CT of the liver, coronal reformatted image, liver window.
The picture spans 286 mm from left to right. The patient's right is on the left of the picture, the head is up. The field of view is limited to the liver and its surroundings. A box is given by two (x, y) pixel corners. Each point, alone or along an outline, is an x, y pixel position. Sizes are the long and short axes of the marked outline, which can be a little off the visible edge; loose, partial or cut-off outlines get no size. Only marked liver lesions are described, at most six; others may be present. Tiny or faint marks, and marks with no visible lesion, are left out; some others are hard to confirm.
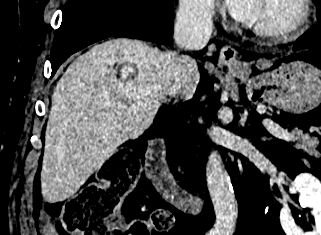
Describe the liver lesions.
Hypoattenuating lesion in the right liver lobe, about 21 by 17 mm.
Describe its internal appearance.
It measures about 80 HU against about 100 HU in the liver around it.
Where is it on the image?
Location on the image: (115, 62)-(137, 80).